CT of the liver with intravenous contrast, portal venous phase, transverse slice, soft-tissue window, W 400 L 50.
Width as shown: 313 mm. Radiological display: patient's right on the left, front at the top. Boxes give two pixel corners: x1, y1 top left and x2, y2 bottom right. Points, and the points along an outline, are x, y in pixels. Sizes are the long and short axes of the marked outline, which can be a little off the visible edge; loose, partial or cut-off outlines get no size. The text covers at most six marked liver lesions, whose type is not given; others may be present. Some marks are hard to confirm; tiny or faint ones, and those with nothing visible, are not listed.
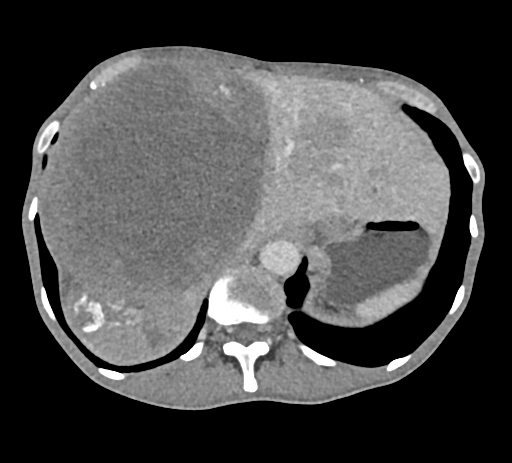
Description: This slice shows two marked liver lesions. (1) Oval hypoattenuating mass lesion, 187 x 124 mm, in the liver, outline 154,62 218,65 258,87 266,98 268,165 259,205 243,241 200,282 180,290 182,313 165,338 152,347 124,352 78,331 68,316 81,278 66,264 52,235 50,179 74,128 103,92 118,78. (2) Hypoattenuating mass lesion, in the left liver lobe, at (319, 137). Lesion 1 is hypoattenuating to the liver parenchyma by about 60 HU (40 versus 100 HU). It is heterogeneous, ranging from about 20 to 80 HU.
IMPRESSION: Multiple liver lesions in both lobes, up to 18.7 cm here.